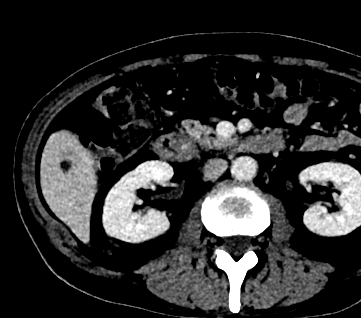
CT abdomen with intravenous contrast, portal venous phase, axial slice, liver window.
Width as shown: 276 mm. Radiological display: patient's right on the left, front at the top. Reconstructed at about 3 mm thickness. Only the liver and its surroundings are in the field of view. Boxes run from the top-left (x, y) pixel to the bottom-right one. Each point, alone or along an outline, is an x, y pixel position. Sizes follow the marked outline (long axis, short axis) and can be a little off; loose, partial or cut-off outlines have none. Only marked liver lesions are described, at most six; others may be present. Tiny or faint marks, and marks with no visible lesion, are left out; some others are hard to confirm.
On this image: This slice shows a hypoattenuating focal lesion in the right lobe. It is hypoattenuating to the liver parenchyma by about 75 HU (25 versus 100 HU). Its margin is well defined. Position: (66, 164).
Impression: Hypoattenuating focal lesion in the right lobe.